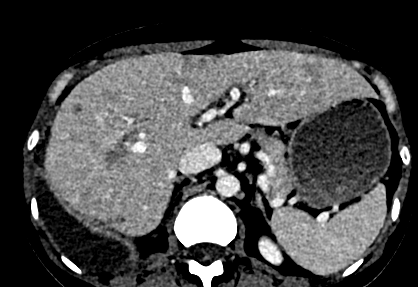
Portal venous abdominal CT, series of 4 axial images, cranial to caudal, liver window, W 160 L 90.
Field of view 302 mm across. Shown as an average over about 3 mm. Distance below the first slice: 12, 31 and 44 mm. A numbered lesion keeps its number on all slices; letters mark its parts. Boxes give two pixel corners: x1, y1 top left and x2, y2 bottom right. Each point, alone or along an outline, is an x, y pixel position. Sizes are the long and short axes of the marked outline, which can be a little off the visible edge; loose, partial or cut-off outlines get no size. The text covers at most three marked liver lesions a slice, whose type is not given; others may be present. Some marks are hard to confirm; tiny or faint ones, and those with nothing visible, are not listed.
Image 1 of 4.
Two marked liver lesions are seen on this slice. (1) Hypoattenuating focal lesion, in the right hepatic lobe, at (113, 155). (2) Hypoattenuating lesion, 7 mm, in the right hepatic lobe, within x1=73 y1=104 x2=81 y2=112. At this size, lesion 2 is too small to characterize.
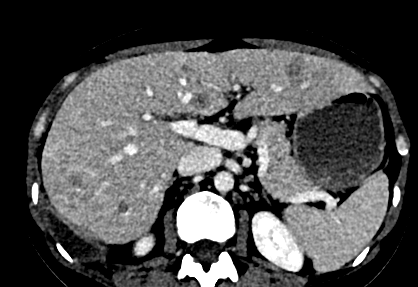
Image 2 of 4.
At least four marked liver lesions are seen on this slice. (3) Hypoattenuating lesion, 15 x 10 mm, in the left hepatic lobe, within x1=288 y1=57 x2=302 y2=76. (4) Round hypoattenuating lesion, 13 x 12 mm, in the left lobe, within x1=192 y1=93 x2=208 y2=108. (5) Hypoattenuating lesion, 8 mm, in the right lobe, posteriorly, within x1=118 y1=202 x2=127 y2=211. Lesion 5 is too small to characterize. Lesion 3's attenuation is about 75 HU; the adjacent liver is about 100 HU.
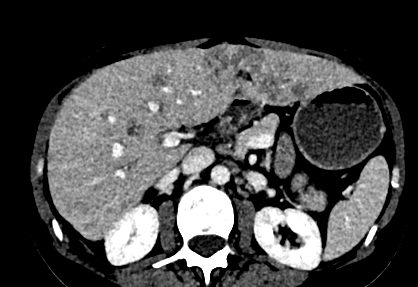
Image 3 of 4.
This slice shows five marked liver lesions. (6) Lobulated hypoattenuating lesion in the left liver lobe, subcapsular, at (218, 61). (7) Hypoattenuating focal lesion in the left liver lobe, at (270, 84). (8) Hypoattenuating lesion, 11 x 11 mm, in the liver, within x1=127 y1=121 x2=141 y2=135. Lesion 6 measures about 80 HU against about 100 HU in the liver around it. It may consist of adjoining lesions.
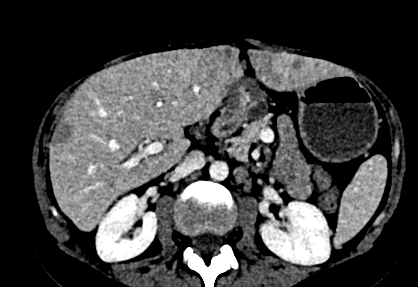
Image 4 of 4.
Four marked liver lesions are seen on this slice. (6) Focal lesion with heterogeneous contrast enhancement, in the left liver lobe, subcapsular, at (219, 58). (9) 16 x 14 mm rounded hypoattenuating focal lesion in the right lobe, within x1=53 y1=121 x2=71 y2=142. (10) Hypoattenuating lesion, 8 x 6 mm, in the left liver lobe, within x1=293 y1=59 x2=301 y2=68. At this size, lesion 10 is too small to characterize.
Impression: More than 15 liver lesions are marked in the scan in both lobes.